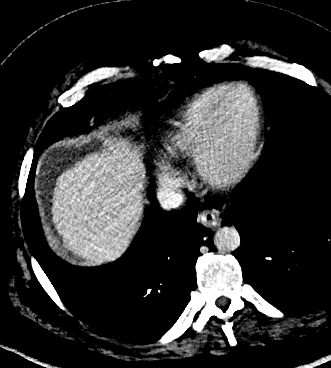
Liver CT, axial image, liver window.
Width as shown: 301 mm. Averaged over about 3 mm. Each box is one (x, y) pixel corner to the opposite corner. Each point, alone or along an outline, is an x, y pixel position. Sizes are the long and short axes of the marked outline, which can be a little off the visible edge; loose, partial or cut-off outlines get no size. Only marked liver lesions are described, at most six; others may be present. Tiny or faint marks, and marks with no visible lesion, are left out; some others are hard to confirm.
FINDINGS: No focal liver lesion is marked on this slice.